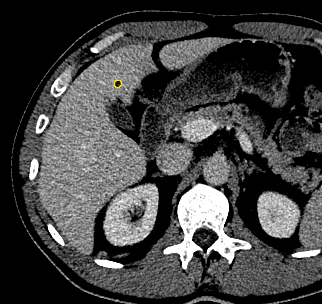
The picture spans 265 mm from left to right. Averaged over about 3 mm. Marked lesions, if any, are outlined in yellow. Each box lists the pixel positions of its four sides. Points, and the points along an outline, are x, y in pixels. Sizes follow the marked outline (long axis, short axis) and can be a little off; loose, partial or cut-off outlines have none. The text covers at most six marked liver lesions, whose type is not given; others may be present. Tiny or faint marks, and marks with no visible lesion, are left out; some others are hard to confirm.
CT of the upper abdomen, axial image, liver window.
- Findings: This slice shows a hypoattenuating lesion in the liver, about 5 mm. At this size it is too small to characterize.
- Impression: Hypoattenuating lesion in the liver, 5 mm on this slice.